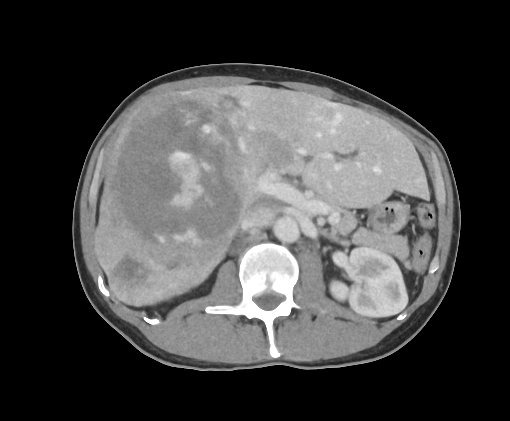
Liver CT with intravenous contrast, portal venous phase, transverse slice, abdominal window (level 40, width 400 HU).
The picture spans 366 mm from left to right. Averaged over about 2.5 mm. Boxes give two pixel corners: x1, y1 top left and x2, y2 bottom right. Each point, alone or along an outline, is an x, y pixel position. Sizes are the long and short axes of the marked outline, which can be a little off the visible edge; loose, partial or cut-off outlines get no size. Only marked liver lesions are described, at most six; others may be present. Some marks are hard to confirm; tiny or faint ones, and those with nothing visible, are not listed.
FINDINGS: Three marked liver lesions are seen on this slice. (1) Large hypoattenuating mass, mostly in the right hepatic lobe, at (158, 191). (2) Lobulated hypoattenuating lesion mainly in the left lobe, at (278, 146). (3) Hypoattenuating, poorly enhancing focal lesion, 2.7 x 2.4 cm, in the right lobe, within x1=112 y1=255 x2=148 y2=287. Lesion 1's attenuation is about 55 HU; the adjacent liver is about 95 HU. It enhances unevenly, from about 40 to 120 HU.
Summary: Three liver lesions in both lobes on this slice. All are hypoattenuating to the liver.